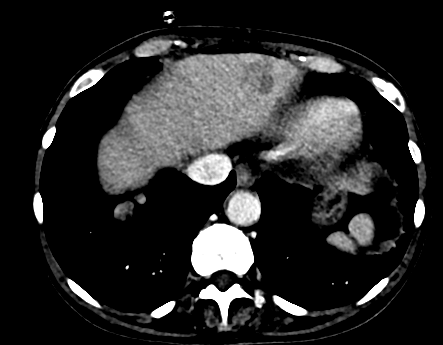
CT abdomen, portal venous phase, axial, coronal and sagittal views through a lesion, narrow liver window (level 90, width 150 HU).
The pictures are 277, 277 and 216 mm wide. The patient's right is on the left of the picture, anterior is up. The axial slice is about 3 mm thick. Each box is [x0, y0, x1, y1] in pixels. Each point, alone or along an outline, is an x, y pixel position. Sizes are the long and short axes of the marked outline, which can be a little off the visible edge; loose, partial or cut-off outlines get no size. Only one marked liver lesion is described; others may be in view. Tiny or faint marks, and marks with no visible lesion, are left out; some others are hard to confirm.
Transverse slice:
A round hypoattenuating lesion is seen in the left hepatic lobe; it measures about 22 by 21 mm on this slice. Its attenuation is about 85 HU; the adjacent liver is about 105 HU. Its outline runs through 257,60 267,60 271,64 273,84 271,90 267,93 260,93 253,90 242,80 244,68 248,64.
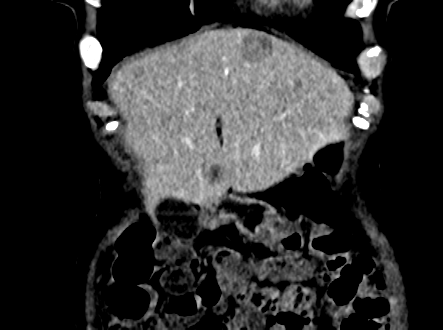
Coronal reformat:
21 by 20 mm. Its edge follows 248,32 258,32 259,34 268,35 271,38 273,47 267,57 259,61 249,61 243,57 242,38.
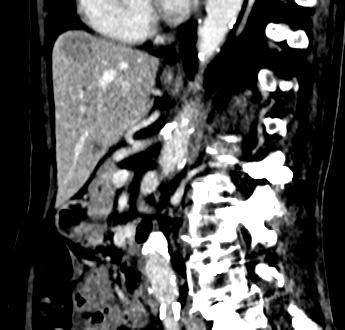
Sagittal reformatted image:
21 by 18 mm. Its edge follows 71,32 80,32 90,38 92,50 85,60 72,60 67,57 61,49 62,38 64,35 70,34.
Summary: The lesion has a longest axial diameter of 22 mm over all slices, spans 19 mm from top to bottom and holds about 4.2 mL.